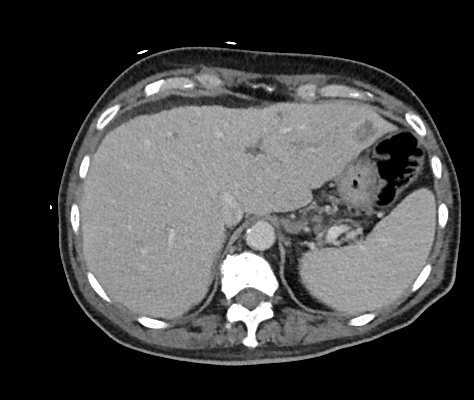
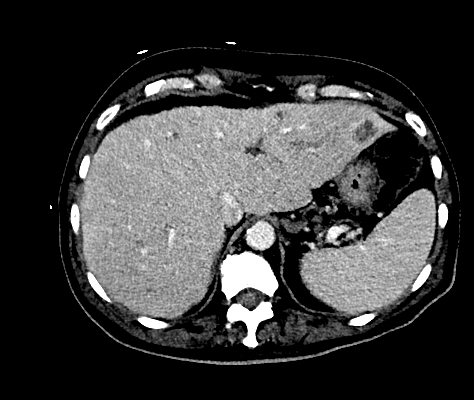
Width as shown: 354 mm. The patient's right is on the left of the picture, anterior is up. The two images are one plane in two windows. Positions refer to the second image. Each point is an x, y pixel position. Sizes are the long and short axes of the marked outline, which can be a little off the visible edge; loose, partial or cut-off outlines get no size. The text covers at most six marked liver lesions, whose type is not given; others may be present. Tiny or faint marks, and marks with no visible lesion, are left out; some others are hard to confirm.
Liver CT with intravenous contrast, portal venous phase, transverse slice, soft-tissue window, then liver window.
There is a hypoattenuating lesion in the left hepatic lobe, measuring about 18 x 15 mm. Its attenuation is about 60 HU; the adjacent liver is about 100 HU.